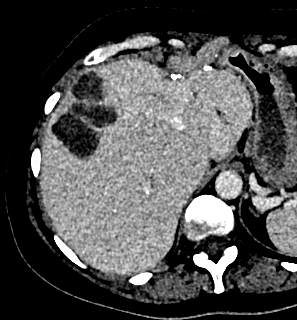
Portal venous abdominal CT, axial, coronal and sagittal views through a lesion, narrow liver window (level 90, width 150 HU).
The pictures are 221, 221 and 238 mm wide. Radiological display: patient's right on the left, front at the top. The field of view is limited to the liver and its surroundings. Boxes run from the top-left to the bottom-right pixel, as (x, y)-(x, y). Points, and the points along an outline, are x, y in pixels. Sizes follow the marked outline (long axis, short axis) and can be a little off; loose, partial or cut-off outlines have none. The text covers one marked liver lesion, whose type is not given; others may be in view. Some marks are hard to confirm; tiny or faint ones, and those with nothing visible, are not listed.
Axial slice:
A hypoattenuating mass lesion is seen in the right lobe; it measures about 64 by 39 mm overall on this slice. It measures about 35 HU against about 110 HU in the liver around it. It is partially enhancing, ranging from about 15 to 80 HU. It may consist of adjoining lesions. It is well circumscribed. Its edge follows (91, 72) (96, 74) (104, 81) (107, 92) (106, 101) (113, 108) (116, 116) (113, 122) (98, 127) (96, 129) (98, 139) (95, 149) (86, 156) (79, 156) (69, 150) (55, 135) (52, 128) (57, 120) (67, 111) (72, 104) (74, 100) (72, 87) (77, 79) (81, 75).
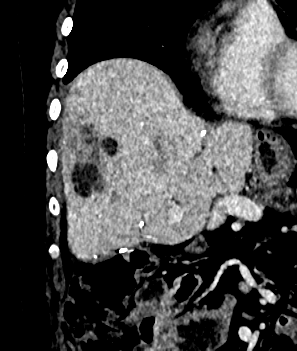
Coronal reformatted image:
55 by 36 mm overall. Its outline runs through (73, 125) (91, 126) (99, 136) (110, 137) (116, 141) (116, 151) (113, 155) (108, 156) (106, 159) (106, 186) (101, 191) (94, 191) (88, 197) (82, 197) (81, 195) (78, 195) (72, 182) (71, 171) (74, 157) (72, 152) (67, 147) (66, 141) (70, 135).
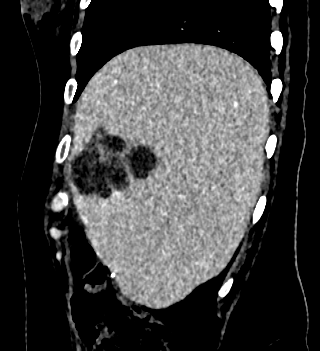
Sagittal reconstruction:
64 by 50 mm. Its outline runs through (98, 126) (102, 126) (106, 132) (112, 136) (123, 138) (128, 145) (145, 146) (155, 157) (155, 166) (150, 174) (144, 178) (136, 178) (131, 175) (126, 187) (120, 190) (114, 188) (108, 197) (100, 197) (97, 194) (80, 193) (72, 176) (72, 160) (89, 143) (92, 134).
Summary: The lesion has a longest axial diameter of 65 mm over all slices, spans 56 mm from top to bottom and holds about 53 mL.